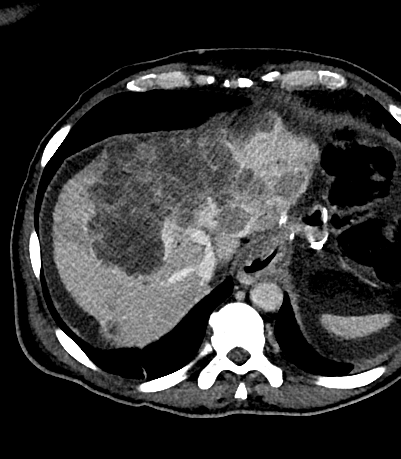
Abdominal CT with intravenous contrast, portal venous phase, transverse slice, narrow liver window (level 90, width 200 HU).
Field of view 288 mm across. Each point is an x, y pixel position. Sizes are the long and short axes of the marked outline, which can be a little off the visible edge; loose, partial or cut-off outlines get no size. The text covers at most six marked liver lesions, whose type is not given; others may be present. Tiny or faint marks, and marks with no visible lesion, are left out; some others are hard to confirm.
At least two marked liver lesions are seen on this slice. (1) Hypoattenuating lesion, 164 x 89 mm overall, in the liver, at (138, 190). (2) Poorly enhancing, hypoattenuating focal lesion in the right lobe, toward the back, at (112, 328). This slice passes near its upper end. Lesion 1's attenuation is about 55 HU; the adjacent liver is about 105 HU. It is partially enhancing, ranging from about 30 to 85 HU. It may consist of adjoining lesions.